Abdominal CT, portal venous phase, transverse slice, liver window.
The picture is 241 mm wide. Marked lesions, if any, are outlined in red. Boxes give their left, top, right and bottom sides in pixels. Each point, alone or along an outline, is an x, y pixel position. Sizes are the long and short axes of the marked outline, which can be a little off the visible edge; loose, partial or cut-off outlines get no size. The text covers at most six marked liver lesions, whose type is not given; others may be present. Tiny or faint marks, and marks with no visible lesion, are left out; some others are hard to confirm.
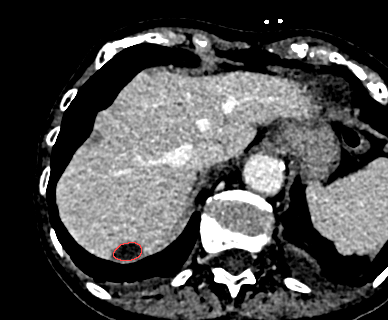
On this image: There is a hypoattenuating focal lesion in the right lobe, toward the back, subcapsular, measuring about 1.7 x 1.0 cm. It measures about 10 HU against about 105 HU in the liver around it. It is well defined.
Conclusion: Hypoattenuating focal lesion in the right lobe, 1.7 cm on this slice.